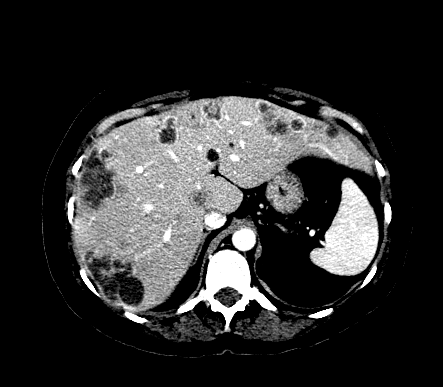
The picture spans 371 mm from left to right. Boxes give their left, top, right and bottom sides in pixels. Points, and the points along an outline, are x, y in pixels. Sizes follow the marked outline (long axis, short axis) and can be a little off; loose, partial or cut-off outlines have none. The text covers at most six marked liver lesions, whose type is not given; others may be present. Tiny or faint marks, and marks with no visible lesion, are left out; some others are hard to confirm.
CT of the upper abdomen, axial image, narrow liver window (level 80, width 150 HU).
There are at least nine marked areas on this slice; they are parts of at least seven liver lesions. (1) 6.1 x 3.7 cm ovoid hypoattenuating mass lesion in the right hepatic lobe, outline (88, 251) (92, 251) (98, 254) (122, 253) (128, 256) (132, 262) (133, 270) (142, 285) (142, 297) (140, 301) (135, 304) (127, 304) (119, 297) (115, 298) (108, 297) (85, 271) (84, 257). (2) Lobulated hypoattenuating lesion in the right liver lobe, 5.0 x 3.9 cm overall, outline (92, 151) (97, 151) (100, 153) (104, 152) (106, 154) (105, 164) (114, 173) (114, 183) (117, 186) (121, 186) (125, 189) (121, 193) (114, 191) (109, 197) (105, 199) (103, 204) (97, 209) (87, 208) (82, 205) (80, 201) (79, 175) (82, 167) (82, 161). (3a) Lobulated hypoattenuating part in the left hepatic lobe, at (276, 125). This slice passes near its upper end. (3b) Oval hypoattenuating part in the liver, at (167, 134). It is larger on the slices below. (4) 1.5 x 1.3 cm hypoattenuating lesion in the left hepatic lobe, outline (210, 101) (214, 102) (218, 107) (218, 113) (216, 117) (210, 117) (204, 111) (204, 106). (5) 1.2 x 1.1 cm round hypoattenuating lesion in the liver, outline (199, 192) (204, 193) (206, 195) (206, 198) (202, 204) (197, 204) (193, 200) (193, 196). Lesion 1 is hypoattenuating to the liver parenchyma by about 65 HU (30 versus 95 HU). Its attenuation is heterogeneous, from about 5 to 85 HU.